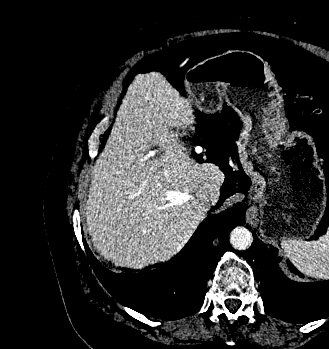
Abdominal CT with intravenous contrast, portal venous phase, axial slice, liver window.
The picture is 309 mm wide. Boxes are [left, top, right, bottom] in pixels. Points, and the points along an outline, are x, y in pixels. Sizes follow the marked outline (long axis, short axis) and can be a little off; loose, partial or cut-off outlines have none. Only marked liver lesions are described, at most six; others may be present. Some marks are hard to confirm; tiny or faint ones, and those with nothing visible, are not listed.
No liver lesion is outlined on this slice. The liver measures about 100 HU.